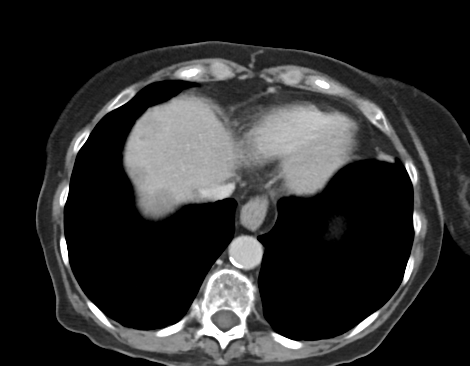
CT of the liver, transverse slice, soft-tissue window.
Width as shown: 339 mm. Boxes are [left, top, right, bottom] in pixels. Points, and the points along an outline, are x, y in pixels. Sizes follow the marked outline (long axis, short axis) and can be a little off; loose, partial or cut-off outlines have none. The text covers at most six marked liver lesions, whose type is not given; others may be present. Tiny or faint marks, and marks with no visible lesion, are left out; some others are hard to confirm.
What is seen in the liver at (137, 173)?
Hypoattenuating focal lesion in the liver, subcapsular. This slice passes near its upper end. Its attenuation is about 80 HU; the adjacent liver is about 110 HU.
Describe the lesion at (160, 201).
Hypoattenuating lesion in the liver. This slice passes near its upper end. It measures about 70 HU against about 110 HU in the liver around it.